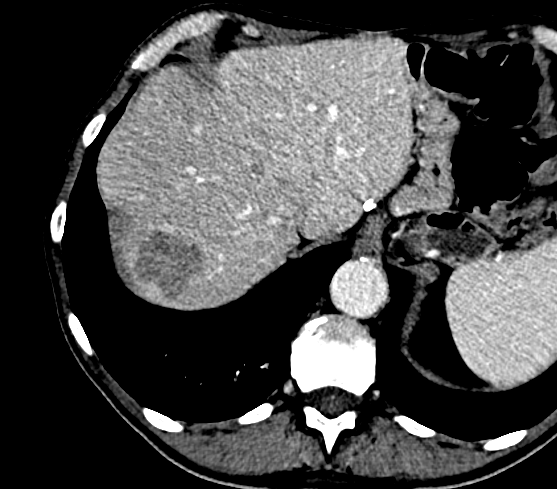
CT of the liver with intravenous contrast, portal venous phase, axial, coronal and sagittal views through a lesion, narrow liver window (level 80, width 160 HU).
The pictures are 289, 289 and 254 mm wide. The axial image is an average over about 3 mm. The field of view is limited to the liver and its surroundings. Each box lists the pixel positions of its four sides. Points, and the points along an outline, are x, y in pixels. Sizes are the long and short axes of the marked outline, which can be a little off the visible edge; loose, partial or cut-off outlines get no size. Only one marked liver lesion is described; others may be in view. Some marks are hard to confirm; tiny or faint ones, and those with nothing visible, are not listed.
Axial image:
There is a rounded hypoattenuating lesion in the right liver lobe, measuring about 37 x 36 mm. Its attenuation is about 70 HU; the adjacent liver is about 90 HU. Location on the image: left=133, top=231, right=203, bottom=298.
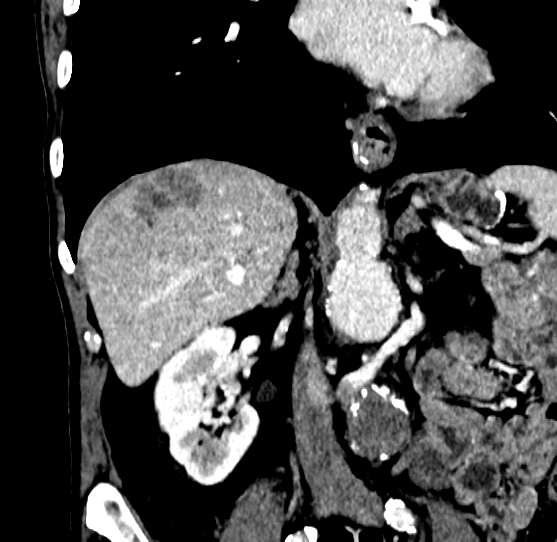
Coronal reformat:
38 x 25 mm. Position: left=134, top=166, right=203, bottom=225.
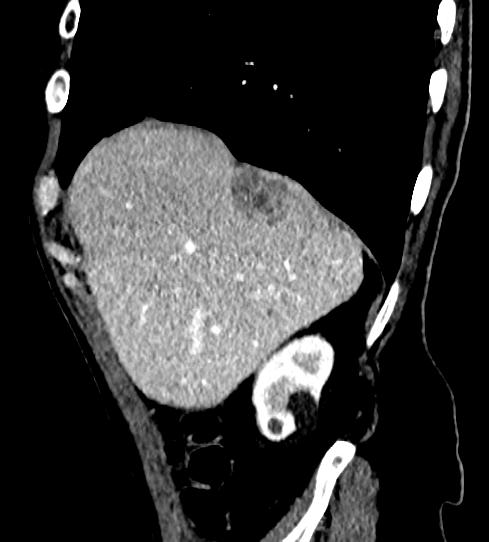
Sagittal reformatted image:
33 x 30 mm. It lies within left=232, top=168, right=293, bottom=225.
Impression: The lesion spans 37 mm transverse, 35 mm anteroposterior and 31 mm craniocaudal, volume about 16 mL.